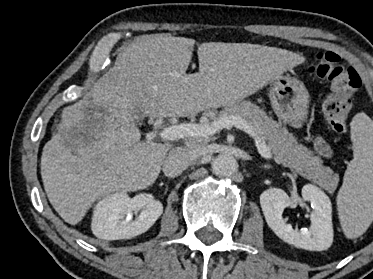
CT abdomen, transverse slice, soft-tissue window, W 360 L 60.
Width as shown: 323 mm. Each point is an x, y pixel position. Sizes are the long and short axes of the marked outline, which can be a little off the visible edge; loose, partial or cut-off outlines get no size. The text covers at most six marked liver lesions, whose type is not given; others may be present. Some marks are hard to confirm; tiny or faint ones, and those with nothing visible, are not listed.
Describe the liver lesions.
This slice shows a hypoattenuating mass lesion in the right lobe.
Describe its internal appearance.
Its attenuation is about 55 HU; the adjacent liver is about 85 HU.
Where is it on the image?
Position: (97, 122).